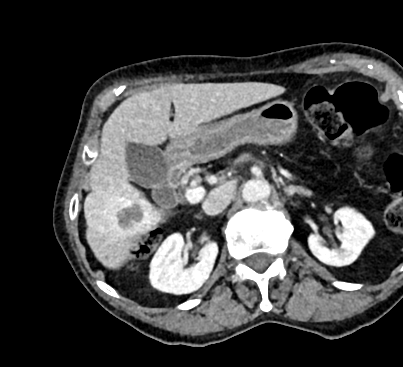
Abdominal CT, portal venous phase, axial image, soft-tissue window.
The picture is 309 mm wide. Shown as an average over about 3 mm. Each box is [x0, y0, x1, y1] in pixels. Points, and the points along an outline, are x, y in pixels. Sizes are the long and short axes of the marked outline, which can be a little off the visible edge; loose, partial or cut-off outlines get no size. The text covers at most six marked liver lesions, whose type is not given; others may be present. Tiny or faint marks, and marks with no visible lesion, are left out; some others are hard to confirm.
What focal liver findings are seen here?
This slice shows a hypoattenuating lesion in the right lobe, about 22 x 16 mm.
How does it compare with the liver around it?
Its margin is well defined.
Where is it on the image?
Position: [117, 204, 142, 228].